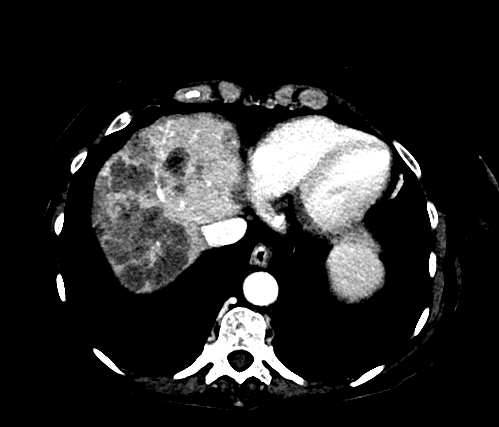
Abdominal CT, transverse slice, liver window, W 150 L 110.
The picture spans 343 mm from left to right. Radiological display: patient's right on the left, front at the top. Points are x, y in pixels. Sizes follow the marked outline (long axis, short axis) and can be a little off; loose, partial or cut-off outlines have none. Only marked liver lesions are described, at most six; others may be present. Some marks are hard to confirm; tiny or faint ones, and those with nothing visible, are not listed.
This slice shows at least four marked areas, which belong to at least two liver lesions. (1a) Large lobulated hypoattenuating part mainly in the right lobe, subcapsular, at (149, 249). This slice passes near its upper end. (1b) Lobulated hypoattenuating part, in the liver, at (176, 164). It is larger on the slices below. (1c) Oval hypoattenuating part, in the left hepatic lobe, at (239, 194). This slice passes near its upper end. (2) Hypoattenuating lesion in the left hepatic lobe, at (229, 138). Part 1a's attenuation is about 85 HU; the adjacent liver is about 135 HU. It is heterogeneous, ranging from about 60 to 125 HU. It may consist of adjoining lesions.